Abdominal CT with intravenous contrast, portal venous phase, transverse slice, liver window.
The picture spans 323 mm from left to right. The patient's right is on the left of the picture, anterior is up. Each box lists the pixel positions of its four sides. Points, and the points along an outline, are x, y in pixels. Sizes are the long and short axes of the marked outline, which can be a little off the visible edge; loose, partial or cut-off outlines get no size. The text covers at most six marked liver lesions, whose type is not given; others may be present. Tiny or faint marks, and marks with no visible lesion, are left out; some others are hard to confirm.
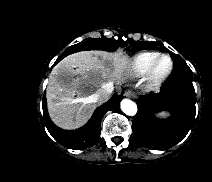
On this image: There is a large hypoattenuating lesion in the liver. Its attenuation is about 85 HU; the adjacent liver is about 110 HU. It could be a cluster of lesions or two adjacent lesions that have merged. It lies at (84, 83).
IMPRESSION: Large hypoattenuating lesion in the liver on this slice.